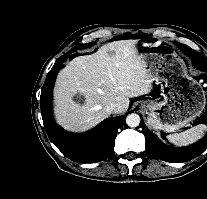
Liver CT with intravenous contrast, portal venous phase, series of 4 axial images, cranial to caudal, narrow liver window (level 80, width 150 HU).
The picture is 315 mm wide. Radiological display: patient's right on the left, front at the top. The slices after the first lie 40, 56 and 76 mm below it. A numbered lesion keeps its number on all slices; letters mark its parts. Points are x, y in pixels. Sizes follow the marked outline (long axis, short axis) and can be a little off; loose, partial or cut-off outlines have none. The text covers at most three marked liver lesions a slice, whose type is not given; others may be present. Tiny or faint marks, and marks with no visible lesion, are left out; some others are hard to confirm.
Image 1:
Two marked liver lesions are seen on this slice. (1) Round poorly enhancing, hypoattenuating lesion, 22 x 19 mm, in the right hepatic lobe, at (79, 98). (2) 12 x 10 mm round hypoattenuating lesion in the left hepatic lobe, at (111, 53). Lesion 1 measures about 60 HU against about 110 HU in the liver around it.
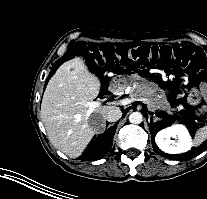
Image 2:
Two focal liver lesions are marked on this slice. (3) 33 x 27 mm hypoattenuating lesion in the right liver lobe, at (96, 122). (4) Hypoattenuating focal lesion in the right hepatic lobe, anteriorly, at (71, 69). Lesion 3's attenuation is about 70 HU; the adjacent liver is about 110 HU.
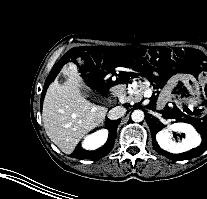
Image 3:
(5) There is a rounded poorly enhancing, hypoattenuating lesion in the right liver lobe, measuring about 18 x 16 mm. Its attenuation is about 55 HU; the adjacent liver is about 115 HU. It is well defined.
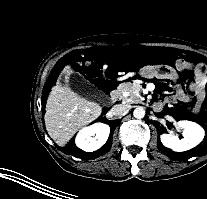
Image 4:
(5) This slice shows an ovoid hypoattenuating, poorly enhancing lesion in the right lobe, about 19 x 13 mm. Its attenuation is about 55 HU; the adjacent liver is about 100 HU.
IMPRESSION: These slices show five marked liver lesions in both lobes. The largest is 2.7 x 3.2 x 3.0 cm in extent (transverse x anteroposterior x craniocaudal), about 12 mL.